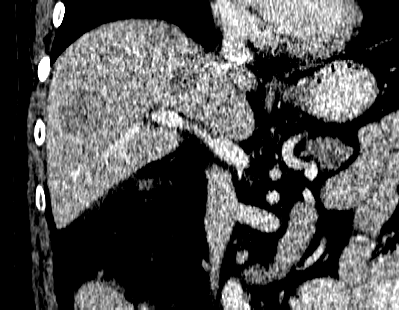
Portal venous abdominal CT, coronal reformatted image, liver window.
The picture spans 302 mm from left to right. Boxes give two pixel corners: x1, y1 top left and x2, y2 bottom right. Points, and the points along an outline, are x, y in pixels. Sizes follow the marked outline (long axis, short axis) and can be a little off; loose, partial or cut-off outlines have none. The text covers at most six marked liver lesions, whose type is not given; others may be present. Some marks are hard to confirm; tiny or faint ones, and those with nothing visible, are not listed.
FINDINGS: This plane shows two marked liver lesions. (1) 39 by 33 mm faintly hypoattenuating lesion in the right lobe, within x1=58 y1=89 x2=105 y2=136. (2) 23 by 21 mm hypoattenuating lesion in the liver, within x1=170 y1=67 x2=196 y2=94. Lesion 1 measures about 80 HU against about 95 HU in the liver around it.
Summary: Multiple liver lesions, up to 3.9 cm here.